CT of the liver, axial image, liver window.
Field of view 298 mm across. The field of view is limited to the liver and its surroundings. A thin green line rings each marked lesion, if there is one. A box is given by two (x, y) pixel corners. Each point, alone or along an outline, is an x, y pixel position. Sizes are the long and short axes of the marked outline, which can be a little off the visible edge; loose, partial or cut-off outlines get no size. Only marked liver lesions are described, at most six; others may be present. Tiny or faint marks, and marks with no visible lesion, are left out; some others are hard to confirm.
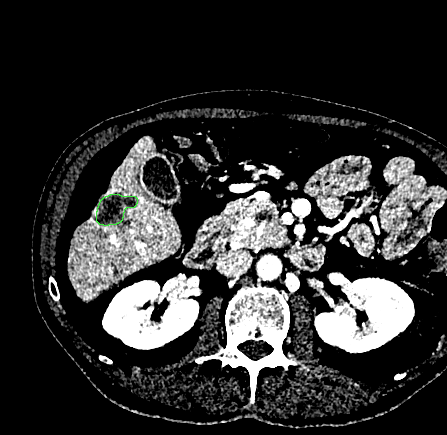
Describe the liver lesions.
There is an ovoid hypoattenuating lesion in the right liver lobe, measuring about 30 x 19 mm.
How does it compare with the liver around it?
It is hypoattenuating to the liver parenchyma by about 85 HU (50 versus 135 HU). It is heterogeneous.